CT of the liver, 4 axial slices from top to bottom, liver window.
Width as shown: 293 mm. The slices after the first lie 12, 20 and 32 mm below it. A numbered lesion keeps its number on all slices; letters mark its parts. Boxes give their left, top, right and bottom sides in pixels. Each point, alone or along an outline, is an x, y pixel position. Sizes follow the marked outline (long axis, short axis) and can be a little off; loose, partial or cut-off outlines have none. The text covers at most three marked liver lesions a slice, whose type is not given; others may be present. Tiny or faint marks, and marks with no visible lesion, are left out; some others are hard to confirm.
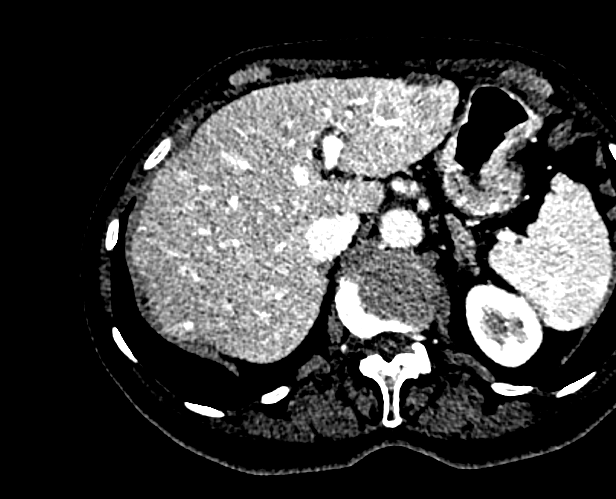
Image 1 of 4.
This slice shows two marked areas that join into one lesion outside it. (1a) Part, in the left liver lobe, at (425, 105). (1b) Hypoattenuating part, 1.5 x 0.6 cm, in the left lobe, subcapsular, within left=407, top=73, right=438, bottom=86.
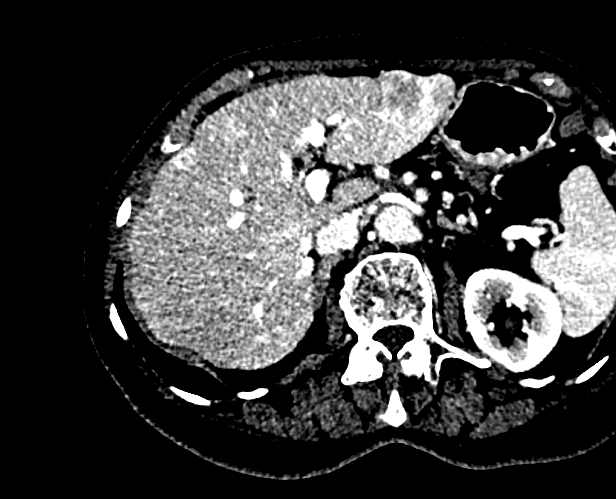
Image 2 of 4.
(1) This slice shows a heterogeneous lesion in the left liver lobe. Its attenuation is heterogeneous, from about 110 to 225 HU. Location on the image: (407, 95).
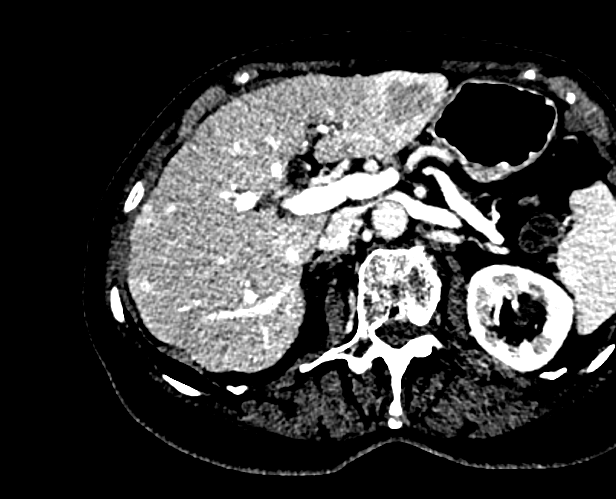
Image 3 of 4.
(1) This slice shows a round hypoattenuating lesion in the left liver lobe, about 2.4 x 2.2 cm. It measures about 140 HU against about 170 HU in the liver around it. Its attenuation is heterogeneous, from about 110 to 175 HU. Location on the image: left=385, top=76, right=434, bottom=122.
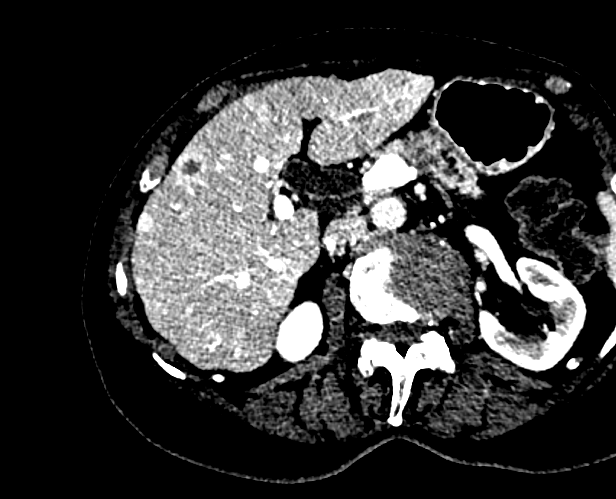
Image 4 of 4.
This slice shows two marked liver lesions. (2) 1.0 x 0.8 cm hypoattenuating lesion in the right lobe, within left=180, top=159, right=199, bottom=176. (3) 0.7 cm hyperattenuating lesion in the right lobe, subcapsular, within left=137, top=217, right=149, bottom=230. Lesion 2 measures about 80 HU against about 155 HU in the liver around it. It is well defined.
IMPRESSION: These slices show three marked liver lesions in both lobes.